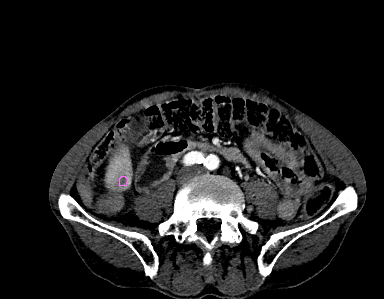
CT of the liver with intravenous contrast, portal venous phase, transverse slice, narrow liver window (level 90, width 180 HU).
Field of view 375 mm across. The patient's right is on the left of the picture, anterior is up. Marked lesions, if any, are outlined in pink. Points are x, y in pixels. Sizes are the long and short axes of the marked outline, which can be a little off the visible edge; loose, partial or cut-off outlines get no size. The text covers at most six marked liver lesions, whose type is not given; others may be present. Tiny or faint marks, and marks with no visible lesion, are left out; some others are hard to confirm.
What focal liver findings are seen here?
There is a hypoattenuating lesion in the right hepatic lobe, measuring about 8 mm. It is too small to characterize.